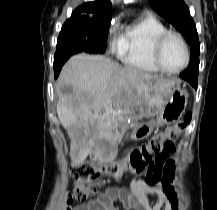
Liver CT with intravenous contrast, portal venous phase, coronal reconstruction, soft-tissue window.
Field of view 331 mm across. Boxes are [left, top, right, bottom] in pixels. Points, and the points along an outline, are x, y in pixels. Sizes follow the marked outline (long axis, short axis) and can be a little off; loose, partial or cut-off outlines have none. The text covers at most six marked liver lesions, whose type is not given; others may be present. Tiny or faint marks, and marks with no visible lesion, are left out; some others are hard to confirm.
{"findings": "There are three marked areas on this plane; they are parts of two liver lesions. (1a) Large hypoattenuating part, in the liver, at (136, 103). (1b) Lobulated hypoattenuating part, mostly in the right hepatic lobe, at (75, 101). (2) Hypoattenuating focal lesion, in the liver, at (101, 111).", "appearance": "Part 1a measures about 75 HU against about 100 HU in the liver around it. It may consist of adjoining lesions.", "impression": "Multiple liver lesions. All are hypoattenuating to the liver."}